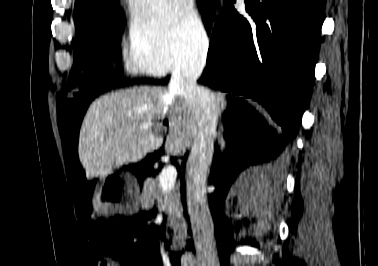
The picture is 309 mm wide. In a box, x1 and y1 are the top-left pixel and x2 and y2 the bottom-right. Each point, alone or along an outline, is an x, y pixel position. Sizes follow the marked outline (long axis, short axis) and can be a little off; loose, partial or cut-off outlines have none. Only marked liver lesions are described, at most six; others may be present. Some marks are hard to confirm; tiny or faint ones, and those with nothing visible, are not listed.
CT abdomen with intravenous contrast, portal venous phase, sagittal reformatted image, narrow liver window (level 90, width 180 HU).
Ovoid hypoattenuating lesion in the liver, about 16 by 11 mm. Its attenuation is about 80 HU; the adjacent liver is about 110 HU. Its bounding box is x1=152 y1=119 x2=165 y2=137.